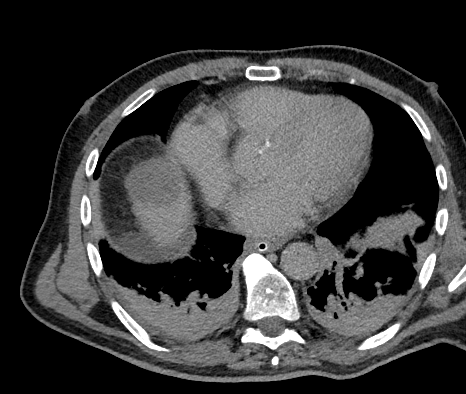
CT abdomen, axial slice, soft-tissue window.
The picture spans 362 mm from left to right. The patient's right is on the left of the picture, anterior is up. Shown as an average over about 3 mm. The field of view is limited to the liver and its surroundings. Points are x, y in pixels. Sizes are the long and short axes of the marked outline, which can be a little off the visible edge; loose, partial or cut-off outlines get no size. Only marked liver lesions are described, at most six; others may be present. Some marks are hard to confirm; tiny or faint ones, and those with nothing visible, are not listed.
Description: There is a hypoattenuating mass in the right liver lobe. This slice passes near its upper end. It measures about 40 HU against about 70 HU in the liver around it. It lies at (156, 184).
Impression: Hypoattenuating mass in the right liver lobe.